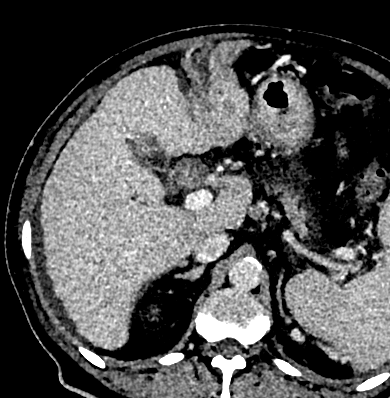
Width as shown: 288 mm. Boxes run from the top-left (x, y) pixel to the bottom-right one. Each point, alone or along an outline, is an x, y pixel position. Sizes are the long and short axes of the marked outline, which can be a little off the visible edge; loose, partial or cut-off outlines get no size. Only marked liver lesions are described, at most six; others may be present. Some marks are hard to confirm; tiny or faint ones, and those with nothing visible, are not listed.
CT of the upper abdomen, axial slice, liver window, W 160 L 60.
FINDINGS: A hypoattenuating lesion is seen in the left liver lobe. This slice passes near its lower end. Its attenuation is about 65 HU; the adjacent liver is about 85 HU. Its outline is notched, as when neighboring lesions touch. Location on the image: (202, 106).
IMPRESSION: Hypoattenuating lesion in the left liver lobe.